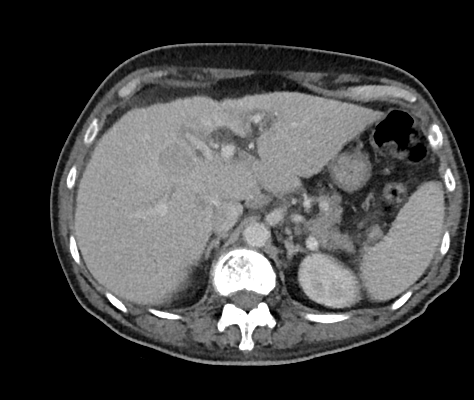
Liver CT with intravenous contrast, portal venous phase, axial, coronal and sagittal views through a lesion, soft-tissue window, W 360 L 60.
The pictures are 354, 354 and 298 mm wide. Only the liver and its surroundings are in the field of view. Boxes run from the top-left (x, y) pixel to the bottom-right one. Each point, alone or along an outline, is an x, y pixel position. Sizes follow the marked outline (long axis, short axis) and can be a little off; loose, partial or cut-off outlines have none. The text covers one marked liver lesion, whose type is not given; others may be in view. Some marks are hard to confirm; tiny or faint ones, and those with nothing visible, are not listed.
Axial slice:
This slice shows a mildly hypoattenuating lesion in the liver, about 28 x 22 mm. It is hypoattenuating to the liver parenchyma by about 15 HU (90 versus 105 HU). Location on the image: (159, 145) to (194, 174).
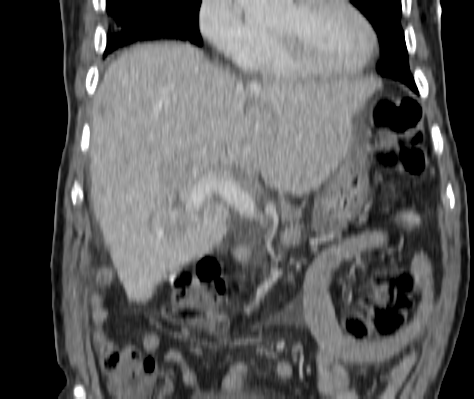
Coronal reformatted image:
Location on the image: (175, 173).
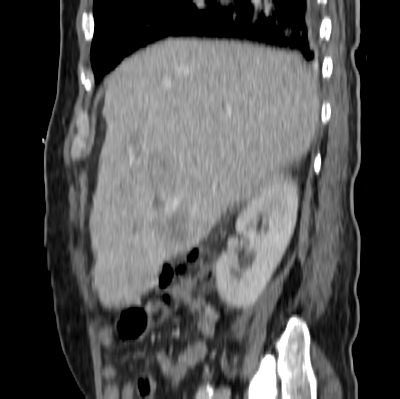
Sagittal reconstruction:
32 x 22 mm. It lies within (146, 151) to (174, 190).
Impression: Mildly hypoattenuating lesion in the liver.